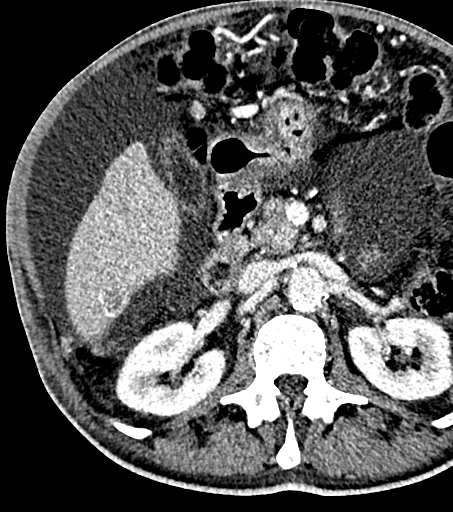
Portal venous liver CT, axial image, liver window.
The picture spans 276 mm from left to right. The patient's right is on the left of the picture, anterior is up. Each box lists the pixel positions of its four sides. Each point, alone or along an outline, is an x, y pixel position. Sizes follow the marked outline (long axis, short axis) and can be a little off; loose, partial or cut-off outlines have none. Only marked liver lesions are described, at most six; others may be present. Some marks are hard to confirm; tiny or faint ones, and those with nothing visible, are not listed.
Findings: There is a slightly hypoattenuating lesion in the right hepatic lobe. Its attenuation is about 60 HU; the adjacent liver is about 75 HU. Location on the image: (113, 300).
Conclusion: Slightly hypoattenuating lesion in the right hepatic lobe.